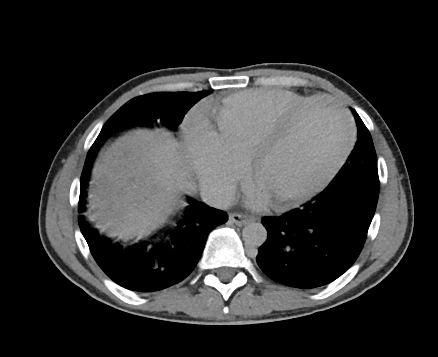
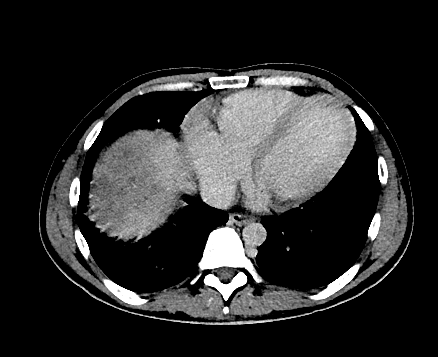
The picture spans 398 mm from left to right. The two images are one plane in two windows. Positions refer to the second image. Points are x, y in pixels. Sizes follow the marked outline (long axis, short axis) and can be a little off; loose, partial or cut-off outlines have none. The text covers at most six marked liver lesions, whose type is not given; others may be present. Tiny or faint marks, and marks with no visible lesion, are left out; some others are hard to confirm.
CT of the upper abdomen, transverse slice, shown in an abdominal window and a narrow liver window.
FINDINGS: A rounded faintly hypoattenuating mass is seen mainly in the right lobe; it measures about 66 x 62 mm on this slice. It measures about 55 HU against about 65 HU in the liver around it.
Conclusion: Rounded faintly hypoattenuating mass mainly in the right lobe, 6.6 cm on this slice.